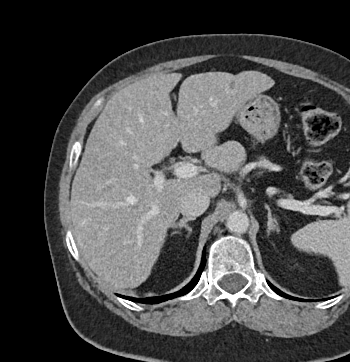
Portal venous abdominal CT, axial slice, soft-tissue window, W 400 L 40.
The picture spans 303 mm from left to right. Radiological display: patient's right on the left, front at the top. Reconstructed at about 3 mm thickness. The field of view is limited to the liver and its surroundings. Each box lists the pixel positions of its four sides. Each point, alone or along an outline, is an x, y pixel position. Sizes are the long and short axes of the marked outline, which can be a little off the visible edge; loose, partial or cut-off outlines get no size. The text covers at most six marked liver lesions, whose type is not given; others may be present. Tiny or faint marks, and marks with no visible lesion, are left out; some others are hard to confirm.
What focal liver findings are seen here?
This slice shows at least two marked liver lesions. (1) Hypoattenuating focal lesion, 6 mm, in the left hepatic lobe, outline (232, 81) (234, 83) (234, 86) (231, 88) (229, 85). (2) Hypoattenuating lesion, in the liver, at (131, 81). Lesion 1 is too small to characterize.